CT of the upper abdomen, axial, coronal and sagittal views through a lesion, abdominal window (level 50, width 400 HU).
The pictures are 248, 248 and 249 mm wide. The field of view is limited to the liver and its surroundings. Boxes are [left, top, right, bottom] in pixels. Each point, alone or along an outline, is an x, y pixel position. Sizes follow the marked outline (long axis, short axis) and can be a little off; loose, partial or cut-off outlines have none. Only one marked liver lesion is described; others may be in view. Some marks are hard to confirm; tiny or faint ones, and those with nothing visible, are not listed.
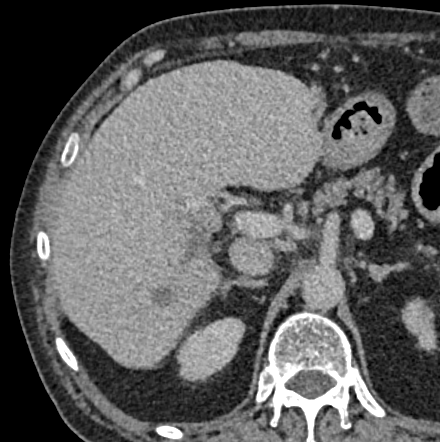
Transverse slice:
This slice shows a round hypoattenuating lesion in the right liver lobe, posteriorly, about 13 by 12 mm. It measures about 35 HU against about 90 HU in the liver around it. Position: [152, 286, 174, 306].
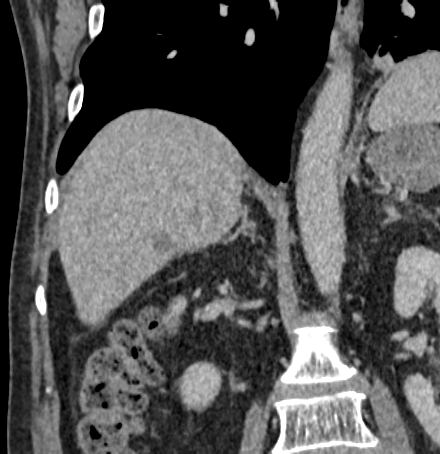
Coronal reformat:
13 by 12 mm. Position: [152, 232, 174, 253].
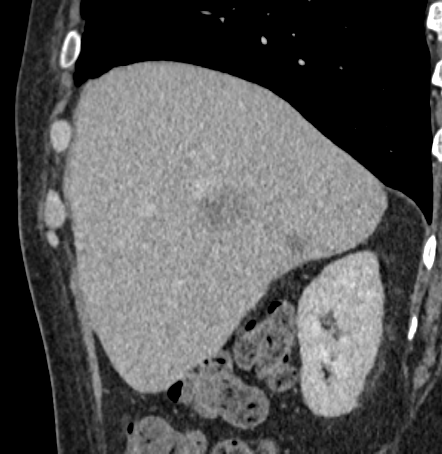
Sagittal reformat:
13 by 11 mm. Its bounding box is [286, 232, 306, 253].
Summary: The lesion spans 13 mm transverse, 12 mm anteroposterior and 12 mm craniocaudal, volume about 0.87 mL.